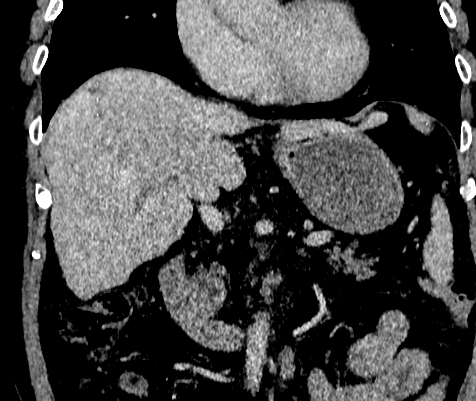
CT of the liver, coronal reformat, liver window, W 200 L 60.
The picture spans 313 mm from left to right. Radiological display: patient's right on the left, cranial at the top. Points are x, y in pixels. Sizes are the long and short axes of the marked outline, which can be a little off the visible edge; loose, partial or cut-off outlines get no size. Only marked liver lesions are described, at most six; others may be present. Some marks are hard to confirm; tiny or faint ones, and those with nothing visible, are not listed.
A hypoattenuating focal lesion is seen in the right liver lobe. It measures about 65 HU against about 95 HU in the liver around it. Location on the image: (96, 88).